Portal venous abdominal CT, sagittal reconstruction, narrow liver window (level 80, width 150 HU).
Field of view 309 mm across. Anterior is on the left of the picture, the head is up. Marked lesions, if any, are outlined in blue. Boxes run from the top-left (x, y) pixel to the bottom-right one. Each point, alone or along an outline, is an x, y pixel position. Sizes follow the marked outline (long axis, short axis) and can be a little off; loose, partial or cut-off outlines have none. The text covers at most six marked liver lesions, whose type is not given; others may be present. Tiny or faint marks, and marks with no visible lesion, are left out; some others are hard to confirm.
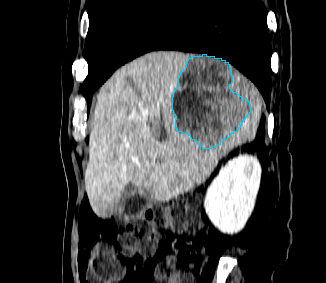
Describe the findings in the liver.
There is a hypoattenuating mass lesion in the right hepatic lobe, abutting the liver capsule, measuring about 88 by 72 mm.
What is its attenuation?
It measures about 60 HU against about 100 HU in the liver around it.